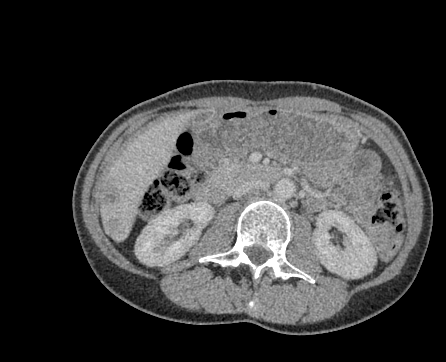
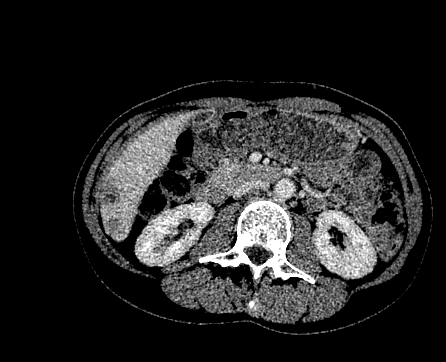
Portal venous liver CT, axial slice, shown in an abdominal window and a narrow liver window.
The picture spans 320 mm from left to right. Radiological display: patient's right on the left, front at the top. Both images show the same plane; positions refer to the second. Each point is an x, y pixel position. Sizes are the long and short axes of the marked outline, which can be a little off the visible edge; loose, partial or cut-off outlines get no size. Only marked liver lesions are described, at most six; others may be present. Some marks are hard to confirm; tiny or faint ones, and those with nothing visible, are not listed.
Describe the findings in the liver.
This slice shows two marked liver lesions. (1) Hypoattenuating lesion, 15 x 12 mm, in the right liver lobe, at (109, 192). (2) Hypoattenuating lesion, 14 x 12 mm, in the right lobe, posteriorly, at (114, 226).
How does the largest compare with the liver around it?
Lesion 1 measures about 60 HU against about 95 HU in the liver around it.